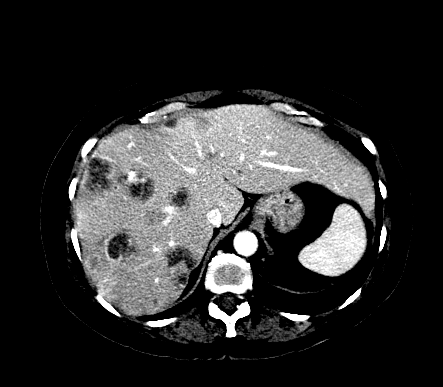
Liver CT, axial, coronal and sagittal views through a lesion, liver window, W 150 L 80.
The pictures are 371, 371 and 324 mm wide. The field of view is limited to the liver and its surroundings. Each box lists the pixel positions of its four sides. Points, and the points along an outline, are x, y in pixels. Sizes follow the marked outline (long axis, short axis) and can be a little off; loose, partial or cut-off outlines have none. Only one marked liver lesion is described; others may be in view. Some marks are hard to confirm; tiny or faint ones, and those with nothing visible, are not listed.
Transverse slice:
Oval hypoattenuating mass lesion in the liver, subcapsular, about 3.2 x 2.4 cm. Its attenuation is about 45 HU; the adjacent liver is about 95 HU. It is heterogeneous, ranging from about 15 to 90 HU. Its edge follows (174, 247) (186, 248) (192, 253) (196, 260) (196, 263) (189, 273) (188, 279) (185, 283) (178, 283) (174, 280) (166, 261) (167, 251).
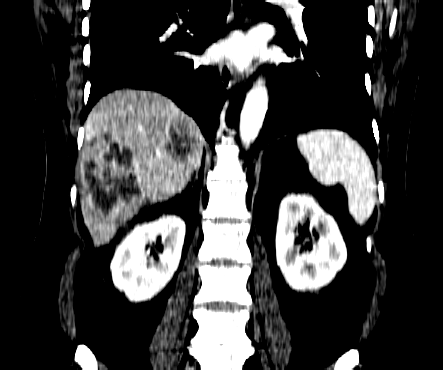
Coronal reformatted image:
3.2 x 2.6 cm. Its outline runs through (178, 122) (180, 125) (184, 125) (186, 130) (195, 137) (192, 154) (190, 154) (186, 160) (175, 160) (174, 157) (170, 157) (170, 155) (165, 151) (169, 139) (170, 128) (172, 125) (177, 125).
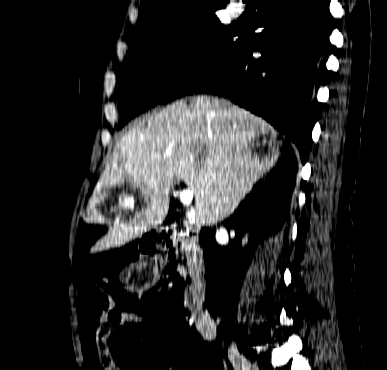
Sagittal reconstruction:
2.9 x 2.6 cm. Outline: (258, 128) (271, 128) (271, 130) (274, 131) (275, 139) (279, 143) (278, 151) (273, 151) (272, 154) (270, 154) (269, 157) (266, 158) (266, 160) (259, 160) (259, 158) (254, 157) (254, 155) (251, 154) (250, 151) (251, 137) (253, 136) (255, 131) (258, 130).
Impression: The lesion has a longest axial diameter of 32 mm over all slices, spans 32 mm from top to bottom and holds about 13 mL.